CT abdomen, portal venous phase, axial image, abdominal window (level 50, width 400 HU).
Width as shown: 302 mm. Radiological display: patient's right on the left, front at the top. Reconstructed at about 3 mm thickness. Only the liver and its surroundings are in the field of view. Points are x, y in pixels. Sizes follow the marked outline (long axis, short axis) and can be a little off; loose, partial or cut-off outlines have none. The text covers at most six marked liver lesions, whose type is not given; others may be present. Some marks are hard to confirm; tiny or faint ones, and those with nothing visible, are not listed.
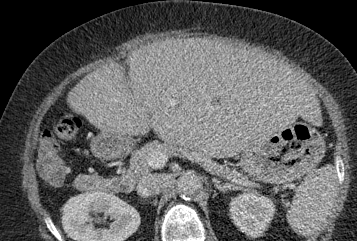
- Findings: Hypoattenuating lesion in the liver. This slice passes near its upper end.
- Position: (216, 101).
- Impression: Hypoattenuating lesion in the liver.